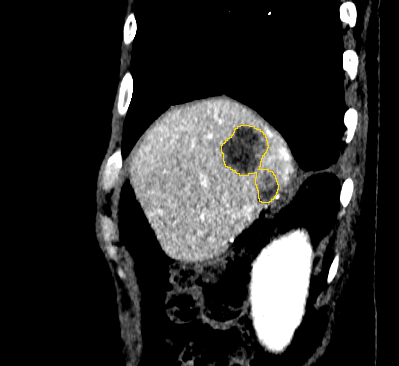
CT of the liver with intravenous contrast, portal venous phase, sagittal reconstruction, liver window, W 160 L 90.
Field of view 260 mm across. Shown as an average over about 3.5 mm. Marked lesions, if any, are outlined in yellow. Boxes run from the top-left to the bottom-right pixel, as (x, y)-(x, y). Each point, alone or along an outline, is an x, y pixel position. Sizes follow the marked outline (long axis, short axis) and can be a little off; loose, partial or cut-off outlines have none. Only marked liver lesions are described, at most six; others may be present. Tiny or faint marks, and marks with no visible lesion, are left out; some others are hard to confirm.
On this image: A hypoattenuating lesion is seen in the right hepatic lobe, toward the back; it measures about 52 x 30 mm overall on this plane. It is hypoattenuating to the liver parenchyma by about 70 HU (50 versus 120 HU). It enhances only in part, measuring from about 30 to 90 HU. Its outline is notched, as when neighboring lesions touch. Its margin is well defined.
Summary: Hypoattenuating lesion, 5.2 cm, in the right hepatic lobe.